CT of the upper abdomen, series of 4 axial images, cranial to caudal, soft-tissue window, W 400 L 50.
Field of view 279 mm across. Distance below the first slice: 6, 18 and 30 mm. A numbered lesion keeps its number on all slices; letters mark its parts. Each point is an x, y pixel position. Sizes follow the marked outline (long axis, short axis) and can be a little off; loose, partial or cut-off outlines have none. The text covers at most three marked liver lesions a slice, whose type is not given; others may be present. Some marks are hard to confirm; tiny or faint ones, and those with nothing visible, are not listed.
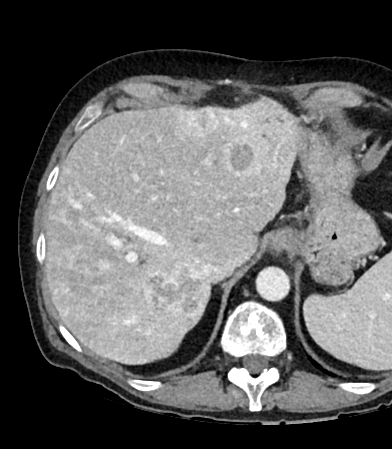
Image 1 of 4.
This slice shows at least three marked liver lesions. (1) Lobulated hypoattenuating lesion, 40 x 24 mm overall, mostly in the right hepatic lobe, at (186, 292). (2) 20 x 18 mm round hypoattenuating lesion in the left lobe, at (241, 156). (3) Hypoattenuating lesion in the right liver lobe, at (82, 286). Lesion 1's attenuation is about 120 HU; the adjacent liver is about 145 HU. Its attenuation is heterogeneous, from about 90 to 160 HU.
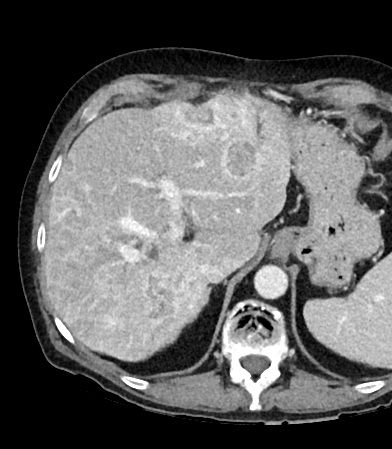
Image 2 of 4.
This slice shows at least three marked liver lesions. (2) Round hypoattenuating lesion, 24 x 22 mm, in the left hepatic lobe, at (241, 157). (1) Lobulated hypoattenuating lesion in the right hepatic lobe, at (162, 297). (4) 23 x 17 mm hypoattenuating lesion in the left lobe, subcapsular, at (202, 113). Lesion 2 measures about 115 HU against about 140 HU in the liver around it.
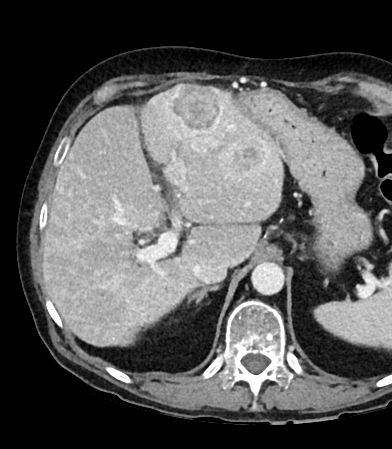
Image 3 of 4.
Two focal liver lesions are marked on this slice. (4) Round hypoattenuating lesion, 36 x 32 mm, in the left lobe, at (198, 106). (2) 21 x 15 mm lesion in the left liver lobe, at (248, 157). Lesion 4 measures about 120 HU against about 150 HU in the liver around it. It is heterogeneous, ranging from about 90 to 145 HU.
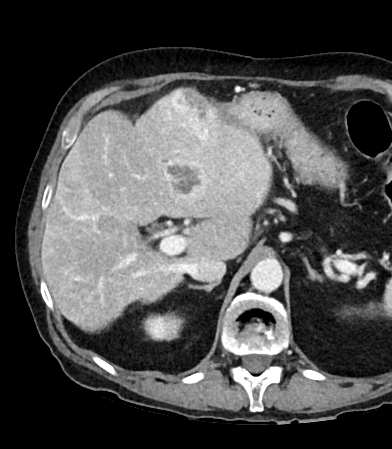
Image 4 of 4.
Two focal liver lesions are marked on this slice. (4) Lesion, in the left lobe, subcapsular, at (190, 99). (5) 25 x 20 mm hypoattenuating lesion in the liver, at (185, 179). Lesion 4 is heterogeneous, ranging from about 85 to 175 HU.
Summary: Five marked liver lesions are seen on these slices in both lobes.